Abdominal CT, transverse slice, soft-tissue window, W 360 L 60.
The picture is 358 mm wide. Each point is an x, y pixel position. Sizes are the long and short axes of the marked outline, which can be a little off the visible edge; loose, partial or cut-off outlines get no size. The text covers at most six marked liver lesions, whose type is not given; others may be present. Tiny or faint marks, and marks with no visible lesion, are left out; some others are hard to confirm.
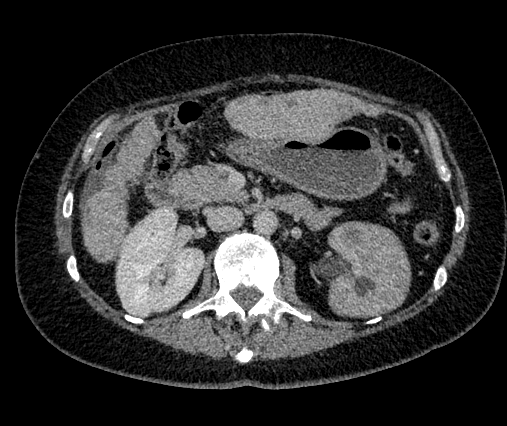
Findings: A hypoattenuating lesion is seen in the left lobe; it measures about 7 by 5 mm on this slice. It is too small to characterize. Position: (290, 103).
Summary: Hypoattenuating lesion in the left lobe, 7 mm on this slice.